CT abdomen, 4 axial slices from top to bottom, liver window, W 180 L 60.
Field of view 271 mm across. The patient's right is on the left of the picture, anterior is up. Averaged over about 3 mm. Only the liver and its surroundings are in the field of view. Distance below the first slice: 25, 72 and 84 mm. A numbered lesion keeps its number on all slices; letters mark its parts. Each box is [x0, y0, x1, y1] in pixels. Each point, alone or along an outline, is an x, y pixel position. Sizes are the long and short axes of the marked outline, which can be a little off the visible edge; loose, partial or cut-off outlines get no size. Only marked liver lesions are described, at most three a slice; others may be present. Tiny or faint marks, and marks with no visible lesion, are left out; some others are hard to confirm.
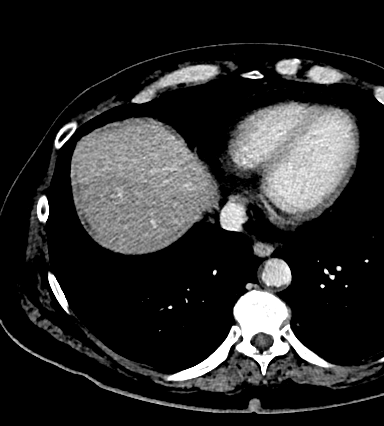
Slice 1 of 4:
No marked lesion here. Liver attenuation is about 75 HU.
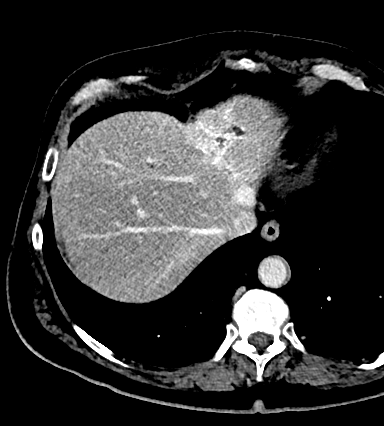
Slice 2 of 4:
(1) A hypoattenuating lesion is seen in the left hepatic lobe; it measures about 7 x 5 mm on this slice. It is too small to characterize. Position: [234, 128, 242, 135].
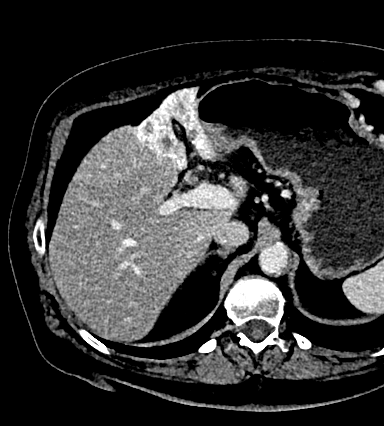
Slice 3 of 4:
(2) This slice shows a hypoattenuating lesion in the liver. It is larger on the slices below. Location on the image: (166, 142).
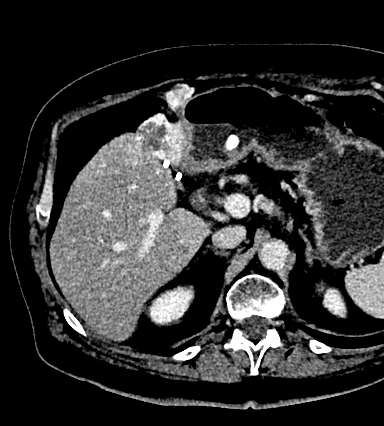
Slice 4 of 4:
(2) This slice shows a heterogeneous lesion in the liver, abutting the liver capsule. Its attenuation is heterogeneous, from about 30 to 140 HU. Position: (157, 135).
Impression: These slices show two marked liver lesions.